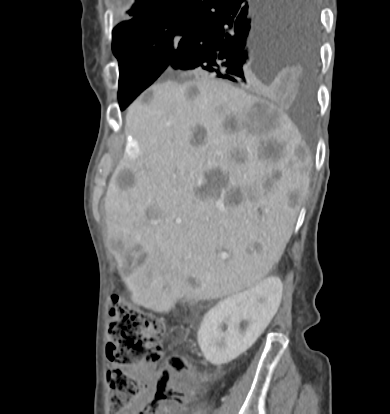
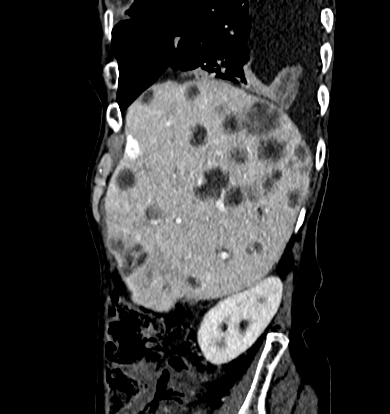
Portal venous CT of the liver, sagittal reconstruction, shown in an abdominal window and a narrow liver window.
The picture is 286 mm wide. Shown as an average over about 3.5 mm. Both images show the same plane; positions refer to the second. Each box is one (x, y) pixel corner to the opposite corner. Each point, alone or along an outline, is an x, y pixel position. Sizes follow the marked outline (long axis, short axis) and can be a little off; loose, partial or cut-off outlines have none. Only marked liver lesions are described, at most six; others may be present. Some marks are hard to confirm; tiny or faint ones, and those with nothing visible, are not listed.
{"findings": "This plane shows at least 13 marked areas, which belong to at least six liver lesions. (1a) Large hypoattenuating part in the right liver lobe, at (262, 118). (2) Hypoattenuating mass, 30 by 25 mm overall, in the right liver lobe, anteriorly, outline 116,239 122,240 127,244 140,244 144,252 146,253 144,263 140,267 136,268 129,275 124,275 121,272 119,257 110,246 111,240. (3a) Poorly enhancing, hypoattenuating part, 17 by 15 mm, in the right hepatic lobe, anteriorly, outline 122,169 130,169 134,173 134,185 128,190 120,189 116,183 116,177. (1b) Hypoattenuating part, 17 by 11 mm, in the right hepatic lobe, outline 197,124 203,127 205,130 205,141 202,145 194,146 191,144 190,139 192,128. (1c) Rounded poorly enhancing, hypoattenuating part, 12 by 12 mm, in the right hepatic lobe, outline 234,149 244,150 246,157 243,163 235,163 231,159 230,156. (1d) 15 by 10 mm ovoid poorly enhancing, hypoattenuating part in the right lobe, posteriorly, outline 297,188 300,190 300,201 297,205 292,207 288,201 288,194 290,191 296,190.", "appearance": "Part 1a's attenuation is about 55 HU; the adjacent liver is about 100 HU. It is partially enhancing, ranging from about 30 to 85 HU. It may consist of adjoining lesions.", "impression": "Multiple liver lesions in the right lobe."}